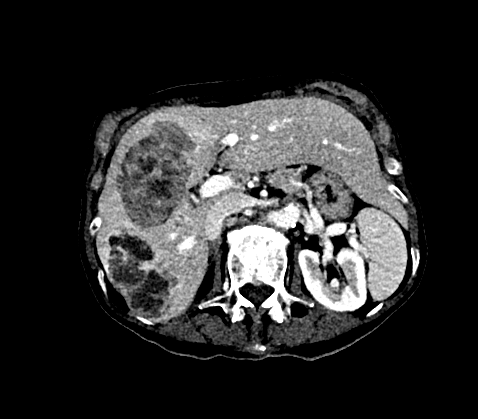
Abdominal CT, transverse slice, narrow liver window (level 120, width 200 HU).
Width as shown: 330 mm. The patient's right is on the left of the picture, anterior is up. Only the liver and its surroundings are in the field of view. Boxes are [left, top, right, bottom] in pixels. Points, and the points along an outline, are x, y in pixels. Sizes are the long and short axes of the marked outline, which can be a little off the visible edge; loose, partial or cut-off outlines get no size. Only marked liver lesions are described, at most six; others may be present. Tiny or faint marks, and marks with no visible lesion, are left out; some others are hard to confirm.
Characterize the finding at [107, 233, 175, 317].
Hypoattenuating lesion in the right liver lobe, subcapsular, about 65 x 35 mm. Its attenuation is about 60 HU; the adjacent liver is about 145 HU. It is heterogeneous, ranging from about 30 to 120 HU.
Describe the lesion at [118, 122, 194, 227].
Hypoattenuating lesion mostly in the right hepatic lobe, about 76 x 48 mm. It is hypoattenuating to the liver parenchyma by about 50 HU (95 versus 145 HU). Its attenuation is heterogeneous, from about 50 to 120 HU.